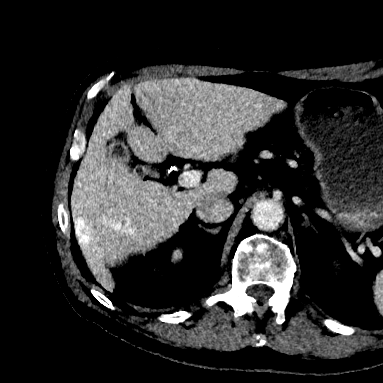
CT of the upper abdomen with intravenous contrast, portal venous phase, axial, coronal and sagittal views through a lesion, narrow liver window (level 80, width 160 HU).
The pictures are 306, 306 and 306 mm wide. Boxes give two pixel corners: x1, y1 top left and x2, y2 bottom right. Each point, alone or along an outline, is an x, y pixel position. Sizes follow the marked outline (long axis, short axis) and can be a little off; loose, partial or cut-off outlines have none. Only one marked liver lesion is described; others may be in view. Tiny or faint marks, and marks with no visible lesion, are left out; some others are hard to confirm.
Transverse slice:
There is an oval hyperattenuating lesion in the right liver lobe, measuring about 16 x 10 mm. It is hyperattenuating to the liver parenchyma by about 35 HU (140 versus 105 HU). It lies within x1=77 y1=221 x2=89 y2=239.
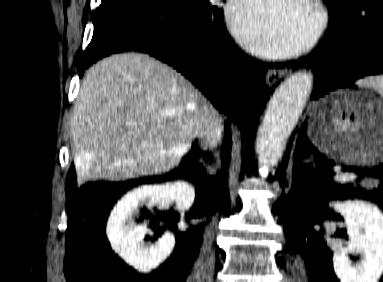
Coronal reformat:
14 x 11 mm. Its bounding box is x1=76 y1=153 x2=90 y2=168.
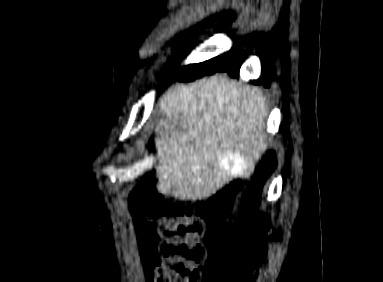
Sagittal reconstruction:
It lies at (230, 162).
IMPRESSION: Oval hyperattenuating lesion in the right liver lobe.